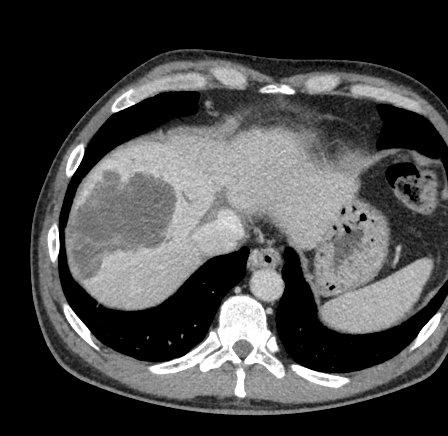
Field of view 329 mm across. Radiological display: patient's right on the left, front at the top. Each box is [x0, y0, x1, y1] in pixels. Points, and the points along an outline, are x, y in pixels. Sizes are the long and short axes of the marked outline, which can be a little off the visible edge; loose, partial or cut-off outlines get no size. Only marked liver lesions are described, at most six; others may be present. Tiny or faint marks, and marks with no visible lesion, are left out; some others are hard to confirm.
Portal venous CT of the liver, transverse slice, abdominal window (level 40, width 400 HU).
On this image: Hypoattenuating lesion mostly in the right hepatic lobe, about 94 x 65 mm. Its attenuation is about 30 HU; the adjacent liver is about 125 HU. It is well circumscribed. Its bounding box is [69, 171, 175, 277].
Summary: Hypoattenuating lesion mostly in the right hepatic lobe, 9.4 cm on this slice.